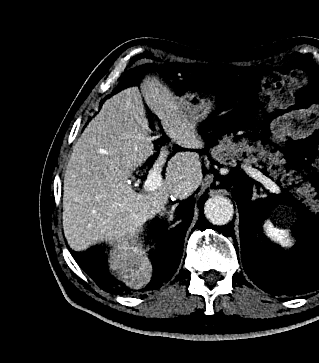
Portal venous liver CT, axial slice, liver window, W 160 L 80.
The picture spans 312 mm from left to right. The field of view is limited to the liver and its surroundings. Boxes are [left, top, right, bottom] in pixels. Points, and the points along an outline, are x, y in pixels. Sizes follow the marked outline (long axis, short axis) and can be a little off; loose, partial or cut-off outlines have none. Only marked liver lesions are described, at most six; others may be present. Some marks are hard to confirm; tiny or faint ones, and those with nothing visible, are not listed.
{"findings": "Lesion in the right liver lobe, posteriorly. It is larger on the slices above.", "position": "It lies at (128, 263).", "impression": "Lesion in the right liver lobe."}